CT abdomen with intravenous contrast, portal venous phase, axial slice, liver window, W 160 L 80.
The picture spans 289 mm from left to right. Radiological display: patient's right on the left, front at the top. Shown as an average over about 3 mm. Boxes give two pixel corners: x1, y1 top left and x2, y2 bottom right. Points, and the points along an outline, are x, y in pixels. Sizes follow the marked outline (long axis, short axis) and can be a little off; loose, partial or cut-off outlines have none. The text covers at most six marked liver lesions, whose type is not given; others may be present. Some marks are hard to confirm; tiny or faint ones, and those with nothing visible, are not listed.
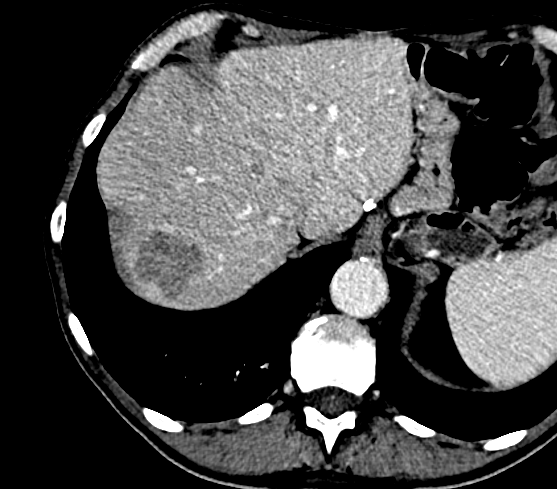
There is a round hypoattenuating mass in the right liver lobe, measuring about 3.7 x 3.6 cm. Its attenuation is about 70 HU; the adjacent liver is about 90 HU. Its edge follows 156,231 196,245 203,257 201,271 190,281 186,291 175,298 163,296 151,285 139,279 134,273 134,260 140,239 144,235.